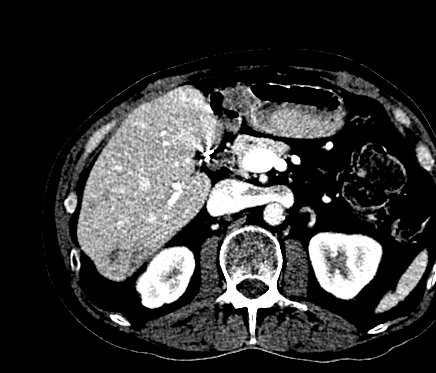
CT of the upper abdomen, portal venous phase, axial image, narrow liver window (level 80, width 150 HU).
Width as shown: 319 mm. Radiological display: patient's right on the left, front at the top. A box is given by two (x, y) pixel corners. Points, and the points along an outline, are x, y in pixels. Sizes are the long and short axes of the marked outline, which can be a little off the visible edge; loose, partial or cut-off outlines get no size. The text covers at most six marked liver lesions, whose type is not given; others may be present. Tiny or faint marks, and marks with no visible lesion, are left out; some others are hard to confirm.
There is a hypoattenuating lesion in the right liver lobe. It is hypoattenuating to the liver parenchyma by about 35 HU (65 versus 100 HU). It lies at (117, 253).